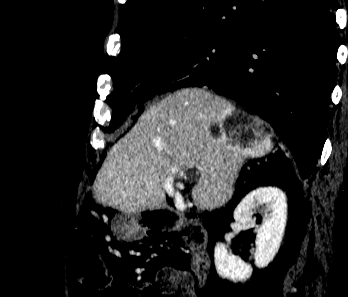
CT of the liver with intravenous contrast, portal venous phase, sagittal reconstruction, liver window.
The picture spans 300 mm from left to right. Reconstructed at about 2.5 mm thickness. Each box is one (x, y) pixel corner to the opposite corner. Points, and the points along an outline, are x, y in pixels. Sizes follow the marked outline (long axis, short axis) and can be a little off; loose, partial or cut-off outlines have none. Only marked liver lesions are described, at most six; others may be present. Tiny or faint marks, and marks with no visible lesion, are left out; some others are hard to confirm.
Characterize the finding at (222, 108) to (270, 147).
Poorly enhancing, hypoattenuating lesion in the right hepatic lobe, posteriorly, abutting the liver capsule, about 42 x 32 mm. Its attenuation is about 55 HU; the adjacent liver is about 115 HU. It is well defined.
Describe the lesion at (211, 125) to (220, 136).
Oval hypoattenuating focal lesion in the right hepatic lobe, about 11 x 8 mm. It is hypoattenuating to the liver parenchyma by about 70 HU (40 versus 110 HU). It is well circumscribed.